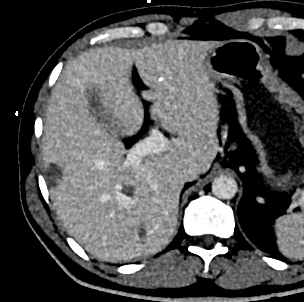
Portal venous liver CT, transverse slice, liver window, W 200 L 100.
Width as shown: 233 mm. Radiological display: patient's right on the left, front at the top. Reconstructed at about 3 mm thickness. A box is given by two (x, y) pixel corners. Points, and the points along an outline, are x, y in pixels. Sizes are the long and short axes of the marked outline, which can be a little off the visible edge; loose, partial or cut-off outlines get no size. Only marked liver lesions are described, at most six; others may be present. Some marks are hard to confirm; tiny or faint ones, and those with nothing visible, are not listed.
{"findings": "This slice shows three marked liver lesions. (1) Hypoattenuating, poorly enhancing focal lesion, 19 x 15 mm, in the right liver lobe, within (44, 163)-(62, 187). (2) Rounded hypoattenuating focal lesion, 10 x 9 mm, in the right hepatic lobe, within (122, 185)-(133, 195). (3) Hypoattenuating focal lesion, in the right hepatic lobe, toward the back, at (141, 230). This slice passes near its lower end.", "appearance": "Lesion 1 measures about 55 HU against about 115 HU in the liver around it. It is well circumscribed.", "impression": "Three liver lesions in the right lobe, the largest 1.9 cm on this slice. All are hypoattenuating to the liver."}